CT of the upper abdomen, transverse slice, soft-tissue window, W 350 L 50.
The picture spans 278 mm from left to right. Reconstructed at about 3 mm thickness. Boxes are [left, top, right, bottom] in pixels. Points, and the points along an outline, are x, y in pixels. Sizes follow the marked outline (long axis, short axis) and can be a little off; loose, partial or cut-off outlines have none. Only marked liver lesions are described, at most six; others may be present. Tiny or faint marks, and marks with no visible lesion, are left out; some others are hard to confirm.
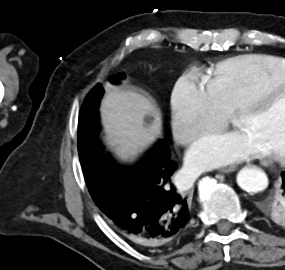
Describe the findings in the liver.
There is a hypoattenuating lesion in the right hepatic lobe, measuring about 15 x 12 mm.
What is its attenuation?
Its attenuation is about 15 HU; the adjacent liver is about 100 HU.
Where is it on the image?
Its outline runs through 149,113 154,116 154,120 151,125 145,127 143,125 143,117 146,114.